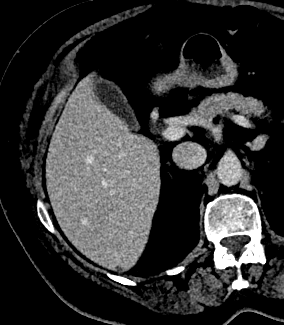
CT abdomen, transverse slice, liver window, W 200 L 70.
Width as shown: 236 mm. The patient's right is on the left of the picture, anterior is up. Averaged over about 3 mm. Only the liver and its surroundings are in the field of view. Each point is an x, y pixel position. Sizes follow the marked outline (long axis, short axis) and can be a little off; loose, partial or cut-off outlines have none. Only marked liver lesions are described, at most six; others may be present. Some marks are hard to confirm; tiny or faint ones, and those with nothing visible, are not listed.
Findings: There is a hypoattenuating lesion in the right hepatic lobe, toward the back, measuring about 6 mm. At this size it is too small to characterize. It lies at (118, 268).
Impression: Hypoattenuating lesion in the right hepatic lobe, up to 6 mm here.